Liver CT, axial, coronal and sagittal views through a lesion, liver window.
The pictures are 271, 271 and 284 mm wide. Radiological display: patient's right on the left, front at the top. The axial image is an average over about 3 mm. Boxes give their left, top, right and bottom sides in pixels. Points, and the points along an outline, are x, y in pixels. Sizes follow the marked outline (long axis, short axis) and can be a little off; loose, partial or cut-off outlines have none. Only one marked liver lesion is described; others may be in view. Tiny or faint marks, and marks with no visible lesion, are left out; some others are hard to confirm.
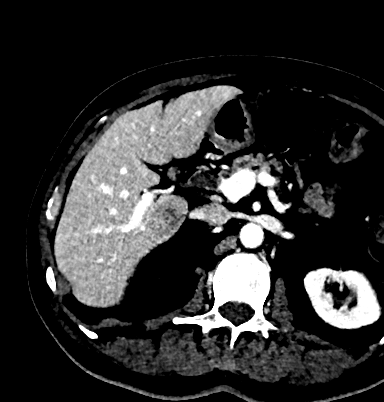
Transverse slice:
There is a hypoattenuating lesion mostly in the right hepatic lobe, measuring about 2.6 x 2.1 cm. Its attenuation is about 90 HU; the adjacent liver is about 120 HU. Its attenuation is heterogeneous, from about 55 to 115 HU. It lies within left=150, top=200, right=184, bottom=233.
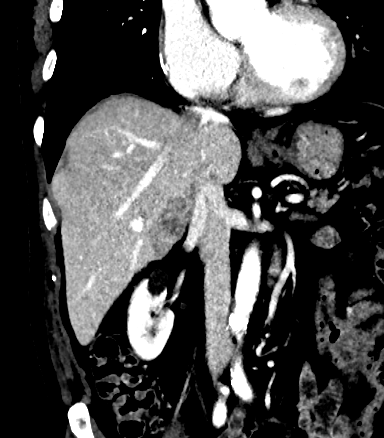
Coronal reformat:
4.1 x 2.1 cm. Position: left=150, top=198, right=186, bottom=252.
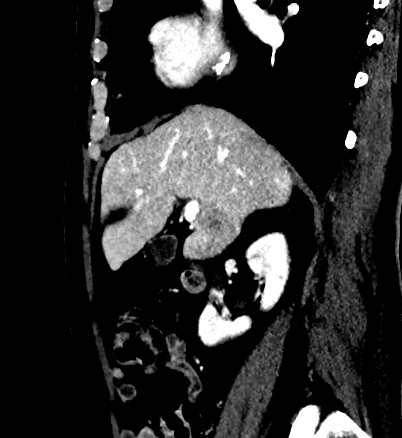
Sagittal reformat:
Location on the image: (213, 222).
Conclusion: Hypoattenuating lesion mostly in the right hepatic lobe.